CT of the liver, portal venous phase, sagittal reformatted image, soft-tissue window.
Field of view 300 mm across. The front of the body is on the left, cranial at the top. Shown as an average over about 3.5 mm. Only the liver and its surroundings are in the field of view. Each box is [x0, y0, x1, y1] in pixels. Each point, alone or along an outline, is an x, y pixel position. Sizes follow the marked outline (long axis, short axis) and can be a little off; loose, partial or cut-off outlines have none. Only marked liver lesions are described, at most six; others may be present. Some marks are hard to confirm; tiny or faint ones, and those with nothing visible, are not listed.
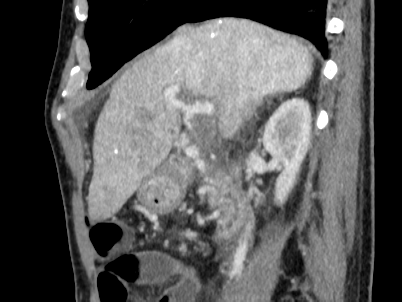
There is a hypoattenuating mass lesion in the liver. It is hypoattenuating to the liver parenchyma by about 20 HU (90 versus 110 HU). Its outline is notched, as when neighboring lesions touch. Position: (142, 138).